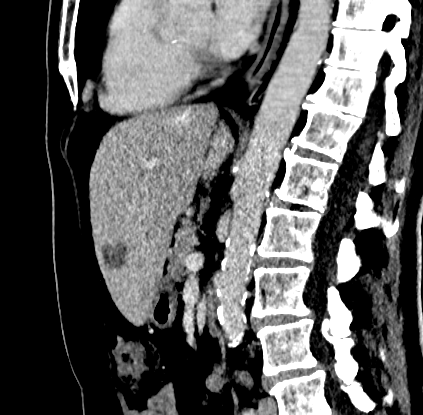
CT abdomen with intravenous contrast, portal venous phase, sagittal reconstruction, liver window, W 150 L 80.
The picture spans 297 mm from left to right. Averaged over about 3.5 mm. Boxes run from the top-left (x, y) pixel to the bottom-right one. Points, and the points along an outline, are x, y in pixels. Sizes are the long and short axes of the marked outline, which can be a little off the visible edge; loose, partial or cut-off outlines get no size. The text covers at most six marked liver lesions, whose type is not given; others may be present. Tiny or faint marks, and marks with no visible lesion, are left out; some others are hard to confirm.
This plane shows a round poorly enhancing, hypoattenuating lesion in the left lobe, about 22 by 20 mm. Its attenuation is about 60 HU; the adjacent liver is about 95 HU. Its outline runs through 113,242 123,242 127,247 126,263 120,269 109,269 105,266 102,260 102,248 104,245 112,244.